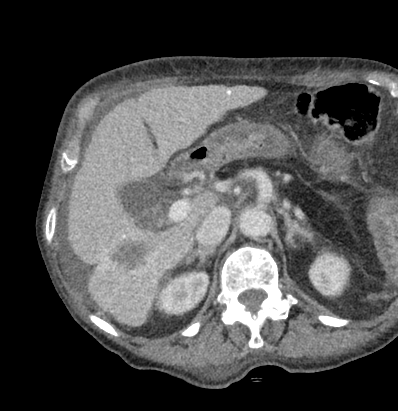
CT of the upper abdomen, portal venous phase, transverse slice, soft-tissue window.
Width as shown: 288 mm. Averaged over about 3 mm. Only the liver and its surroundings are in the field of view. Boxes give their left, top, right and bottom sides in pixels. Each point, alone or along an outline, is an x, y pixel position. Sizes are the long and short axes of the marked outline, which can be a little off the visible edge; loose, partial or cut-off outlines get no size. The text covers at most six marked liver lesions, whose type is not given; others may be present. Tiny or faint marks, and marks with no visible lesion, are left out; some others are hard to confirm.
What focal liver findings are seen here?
A hypoattenuating, poorly enhancing lesion is seen in the right liver lobe; it measures about 28 by 22 mm on this slice.
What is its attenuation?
Its attenuation is about 50 HU; the adjacent liver is about 115 HU.
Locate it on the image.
Its bounding box is left=111, top=241, right=147, bottom=270.